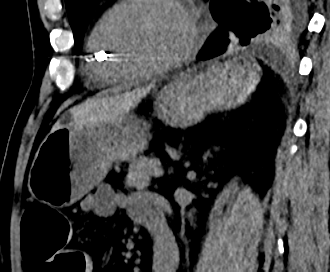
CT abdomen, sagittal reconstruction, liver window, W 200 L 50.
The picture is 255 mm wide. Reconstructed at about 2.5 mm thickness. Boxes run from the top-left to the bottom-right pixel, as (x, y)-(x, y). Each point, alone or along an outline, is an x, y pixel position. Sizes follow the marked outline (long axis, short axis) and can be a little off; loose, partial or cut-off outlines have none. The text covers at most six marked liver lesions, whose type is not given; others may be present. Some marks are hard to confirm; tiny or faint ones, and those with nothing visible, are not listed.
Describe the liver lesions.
There is a hypoattenuating focal lesion in the left lobe, abutting the liver capsule, measuring about 1.1 x 0.9 cm.
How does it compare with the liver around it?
Its attenuation is about 5 HU; the adjacent liver is about 55 HU.
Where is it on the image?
It lies within (60, 112)-(72, 124).